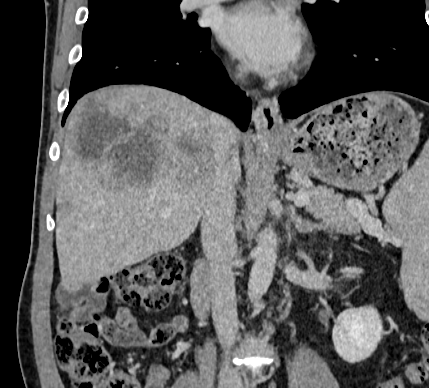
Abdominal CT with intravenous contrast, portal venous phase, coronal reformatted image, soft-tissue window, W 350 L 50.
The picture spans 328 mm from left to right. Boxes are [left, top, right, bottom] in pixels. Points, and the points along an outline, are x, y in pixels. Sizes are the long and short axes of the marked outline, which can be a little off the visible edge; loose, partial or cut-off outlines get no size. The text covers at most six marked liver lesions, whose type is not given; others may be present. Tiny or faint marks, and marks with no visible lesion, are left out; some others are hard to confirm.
Two focal liver lesions are marked on this plane. (1) Large lobulated hypoattenuating lesion, mainly in the right lobe, at (135, 148). (2) Round hypoattenuating lesion, 12 x 11 mm, in the right liver lobe, within [59, 201, 73, 213]. Lesion 1's attenuation is about 45 HU; the adjacent liver is about 90 HU. It is partially enhancing, ranging from about 10 to 85 HU. Its outline is notched, as when neighboring lesions touch.